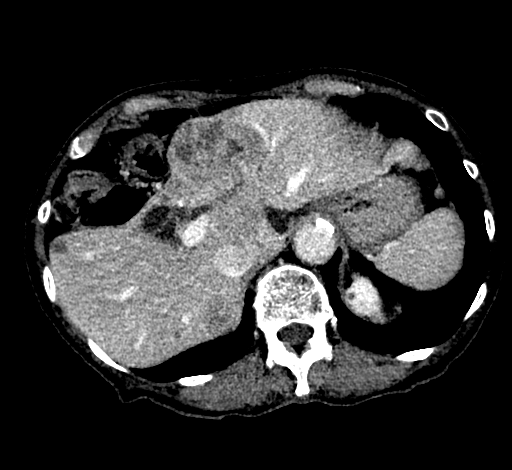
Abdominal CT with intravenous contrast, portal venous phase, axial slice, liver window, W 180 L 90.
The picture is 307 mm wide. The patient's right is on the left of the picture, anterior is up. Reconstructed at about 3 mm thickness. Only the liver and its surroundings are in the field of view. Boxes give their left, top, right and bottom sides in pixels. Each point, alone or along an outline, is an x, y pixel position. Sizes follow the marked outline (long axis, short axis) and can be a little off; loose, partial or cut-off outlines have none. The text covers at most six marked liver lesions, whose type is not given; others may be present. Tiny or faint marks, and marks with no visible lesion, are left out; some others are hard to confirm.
Four marked liver lesions are seen on this slice. (1) Ovoid mildly hypoattenuating lesion, 56 by 43 mm, in the liver, outline (214, 118) (227, 118) (252, 127) (259, 133) (263, 140) (265, 154) (251, 169) (235, 173) (224, 186) (217, 188) (198, 188) (192, 185) (179, 171) (173, 150) (174, 143) (178, 132) (187, 123) (201, 119). (2) Hypoattenuating lesion, mainly in the right lobe, at (218, 314). This slice passes near its upper end. (3) 16 by 12 mm hypoattenuating lesion in the liver, outline (272, 209) (280, 210) (288, 218) (284, 225) (287, 230) (282, 233) (274, 230) (268, 223) (267, 213). (4) 8 mm hypoattenuating focal lesion in the right hepatic lobe, outline (59, 240) (65, 243) (66, 249) (63, 252) (56, 252) (53, 249) (53, 245). At this size, lesion 4 is too small to characterize. Lesion 1's attenuation is about 90 HU; the adjacent liver is about 105 HU. It shows heterogeneous contrast enhancement, from about 55 to 110 HU.